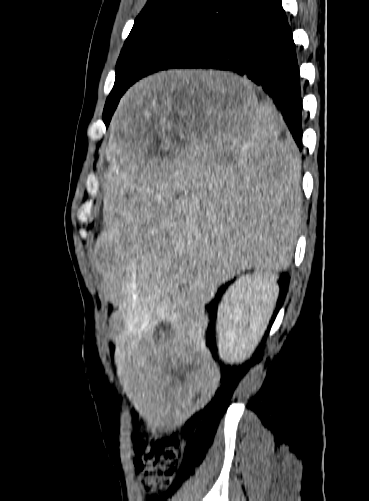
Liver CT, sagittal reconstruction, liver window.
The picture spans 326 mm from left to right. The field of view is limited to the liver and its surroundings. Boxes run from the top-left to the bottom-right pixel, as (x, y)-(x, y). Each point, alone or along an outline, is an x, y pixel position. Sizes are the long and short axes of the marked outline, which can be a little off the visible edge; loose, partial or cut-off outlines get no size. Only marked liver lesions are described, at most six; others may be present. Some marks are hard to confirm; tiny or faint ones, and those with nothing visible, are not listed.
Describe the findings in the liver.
This plane shows at least five marked areas, which belong to at least four liver lesions. (1) Large mildly hypoattenuating mass in the right liver lobe, subcapsular, at (176, 140). (2a) Large lobulated slightly hypoattenuating part in the right hepatic lobe, at (184, 368). (3) Mildly hypoattenuating focal lesion, in the right lobe, toward the front, at (118, 323). (4) 9 mm hypoattenuating focal lesion in the right hepatic lobe, posteriorly, within (279, 131)-(287, 139). (2b) Hypoattenuating part, 9 x 7 mm, in the right hepatic lobe, within (193, 392)-(201, 400).
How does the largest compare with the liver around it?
Lesion 1 measures about 70 HU against about 85 HU in the liver around it.